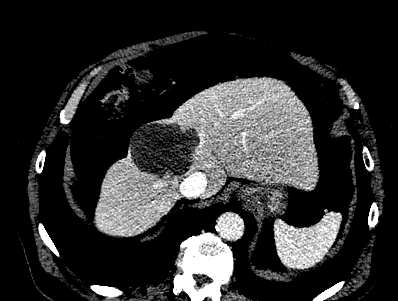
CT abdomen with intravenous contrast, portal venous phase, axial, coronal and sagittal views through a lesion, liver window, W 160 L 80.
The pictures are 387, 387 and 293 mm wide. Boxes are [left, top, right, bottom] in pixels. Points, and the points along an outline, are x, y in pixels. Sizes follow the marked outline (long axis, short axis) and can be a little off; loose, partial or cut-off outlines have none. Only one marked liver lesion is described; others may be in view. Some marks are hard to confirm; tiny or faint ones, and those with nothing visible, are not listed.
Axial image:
This slice shows a hypoattenuating lesion in the liver, subcapsular, about 68 x 53 mm. It is hypoattenuating to the liver parenchyma by about 80 HU (25 versus 105 HU). It is well defined. Its bounding box is [130, 123, 198, 176].
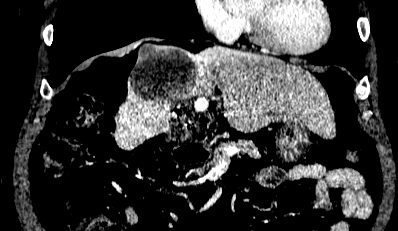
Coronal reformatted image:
67 x 57 mm. It lies within [130, 45, 196, 101].
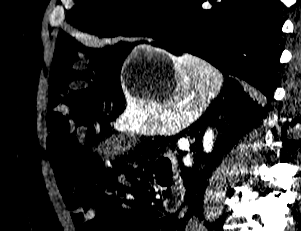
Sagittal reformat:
62 x 52 mm. Position: [123, 46, 175, 104].
IMPRESSION: The lesion is 6.7 x 5.3 x 6.0 cm in extent (transverse x anteroposterior x craniocaudal), about 110 mL.